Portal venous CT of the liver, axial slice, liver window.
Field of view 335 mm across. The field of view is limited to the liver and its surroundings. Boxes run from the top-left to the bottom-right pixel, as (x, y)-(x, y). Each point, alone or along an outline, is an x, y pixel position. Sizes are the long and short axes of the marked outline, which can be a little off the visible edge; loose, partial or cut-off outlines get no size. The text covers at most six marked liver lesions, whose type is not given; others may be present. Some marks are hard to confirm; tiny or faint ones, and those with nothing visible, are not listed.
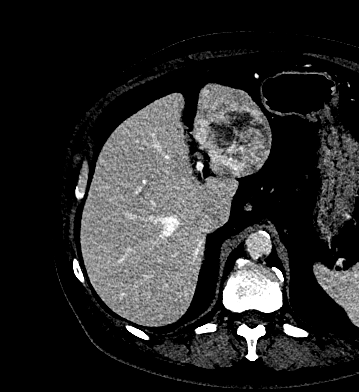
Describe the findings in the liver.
Large hypoattenuating lesion in the left lobe, subcapsular.
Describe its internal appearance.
Its attenuation is about 95 HU; the adjacent liver is about 125 HU. It enhances unevenly, from about 50 to 130 HU.
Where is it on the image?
Location on the image: (247, 140).